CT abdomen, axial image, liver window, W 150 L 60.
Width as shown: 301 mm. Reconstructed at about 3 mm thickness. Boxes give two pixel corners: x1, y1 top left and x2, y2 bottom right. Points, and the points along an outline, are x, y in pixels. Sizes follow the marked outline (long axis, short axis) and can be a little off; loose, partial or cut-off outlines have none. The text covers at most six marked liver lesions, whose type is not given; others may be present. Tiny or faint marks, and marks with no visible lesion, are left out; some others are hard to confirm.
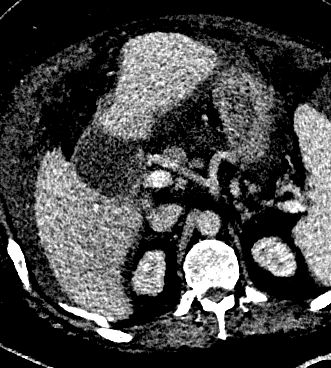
- Findings: No marked lesion here.